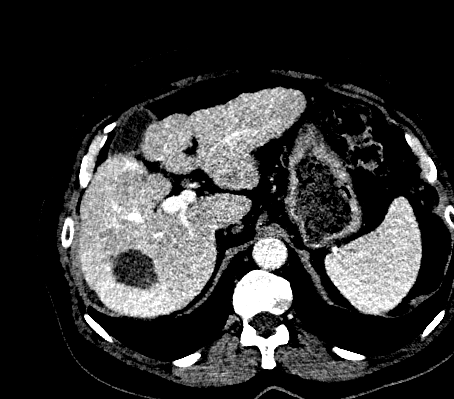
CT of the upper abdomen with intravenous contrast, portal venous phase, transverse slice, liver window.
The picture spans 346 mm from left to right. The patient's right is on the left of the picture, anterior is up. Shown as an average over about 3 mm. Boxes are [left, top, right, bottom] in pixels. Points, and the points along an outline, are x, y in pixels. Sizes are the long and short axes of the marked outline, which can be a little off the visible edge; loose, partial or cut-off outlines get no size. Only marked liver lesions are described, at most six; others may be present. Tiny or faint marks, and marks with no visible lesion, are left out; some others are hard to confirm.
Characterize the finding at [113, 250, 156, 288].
Hypoattenuating mass lesion in the right hepatic lobe, toward the back, about 36 x 28 mm. Its attenuation is about 30 HU; the adjacent liver is about 120 HU. Its margin is well defined.
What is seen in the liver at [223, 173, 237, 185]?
Hypoattenuating lesion in the liver, about 12 x 9 mm. It measures about 80 HU against about 100 HU in the liver around it.
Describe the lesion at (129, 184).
Faintly hypoattenuating lesion in the right liver lobe. It is hypoattenuating to the liver parenchyma by about 15 HU (100 versus 115 HU).